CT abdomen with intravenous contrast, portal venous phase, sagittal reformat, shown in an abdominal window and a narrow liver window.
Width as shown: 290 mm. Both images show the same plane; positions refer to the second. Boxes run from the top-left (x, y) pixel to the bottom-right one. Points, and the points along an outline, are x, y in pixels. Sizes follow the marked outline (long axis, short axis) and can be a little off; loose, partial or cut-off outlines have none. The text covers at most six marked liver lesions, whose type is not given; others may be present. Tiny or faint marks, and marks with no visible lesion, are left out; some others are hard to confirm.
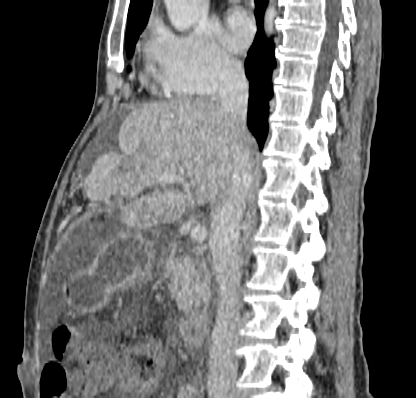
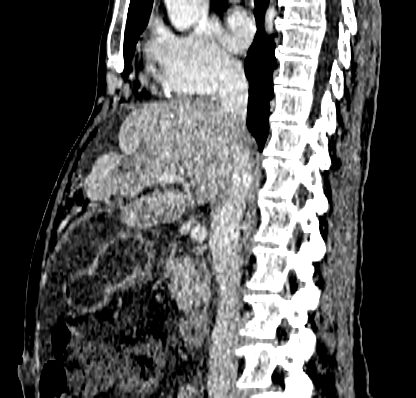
FINDINGS: There is a hypoattenuating lesion in the left lobe. It is hypoattenuating to the liver parenchyma by about 20 HU (80 versus 100 HU). It shows heterogeneous contrast enhancement, from about 50 to 110 HU. It lies at (132, 168).
Conclusion: Hypoattenuating lesion in the left lobe.